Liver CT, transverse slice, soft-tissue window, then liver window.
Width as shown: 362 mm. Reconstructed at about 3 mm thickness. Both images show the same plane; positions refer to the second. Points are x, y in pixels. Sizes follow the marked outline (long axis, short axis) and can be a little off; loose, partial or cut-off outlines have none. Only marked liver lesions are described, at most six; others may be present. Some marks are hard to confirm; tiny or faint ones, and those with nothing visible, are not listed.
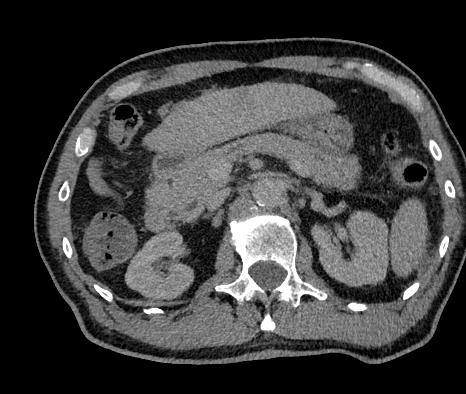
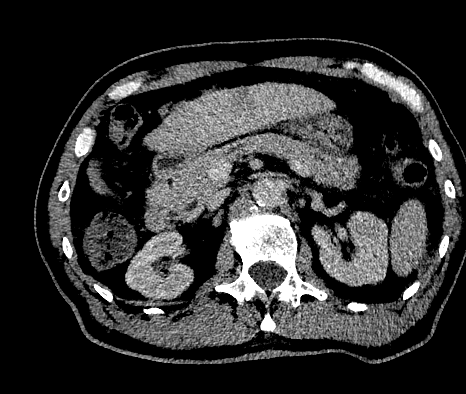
On this image: This slice shows a slightly hypoattenuating lesion in the left liver lobe. It is larger on the slices above. It measures about 55 HU against about 70 HU in the liver around it. Position: (241, 98).
Summary: Slightly hypoattenuating lesion in the left liver lobe on this slice.